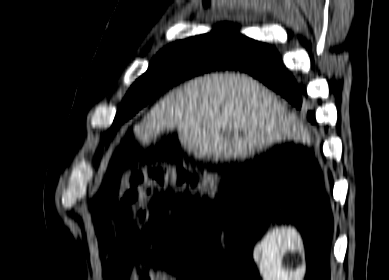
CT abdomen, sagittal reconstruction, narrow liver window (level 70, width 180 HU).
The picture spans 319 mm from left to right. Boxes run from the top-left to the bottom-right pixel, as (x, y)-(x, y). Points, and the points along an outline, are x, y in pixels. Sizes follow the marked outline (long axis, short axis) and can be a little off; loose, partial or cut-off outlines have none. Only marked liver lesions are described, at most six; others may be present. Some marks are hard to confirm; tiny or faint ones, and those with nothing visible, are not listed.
- Findings: A hypoattenuating lesion is seen in the liver.
- Appearance: It is hypoattenuating to the liver parenchyma by about 25 HU (60 versus 85 HU).
- Position: (227, 135).
- Impression: Hypoattenuating lesion in the liver.